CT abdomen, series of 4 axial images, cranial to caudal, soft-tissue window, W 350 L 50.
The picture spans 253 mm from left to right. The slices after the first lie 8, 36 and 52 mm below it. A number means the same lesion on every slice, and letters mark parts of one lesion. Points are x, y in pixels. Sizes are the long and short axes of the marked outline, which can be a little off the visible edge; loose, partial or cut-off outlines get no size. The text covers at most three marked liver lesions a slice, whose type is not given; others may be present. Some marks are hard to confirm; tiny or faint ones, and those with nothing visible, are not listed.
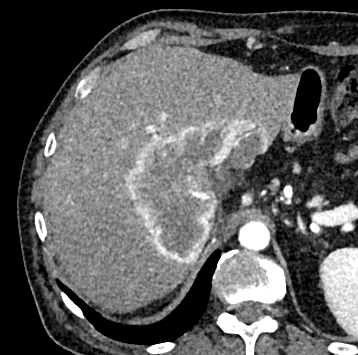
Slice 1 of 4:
(1) There is a large lesion in the liver. Its attenuation is heterogeneous, from about 25 to 110 HU. It could be a cluster of lesions or two adjacent lesions that have merged. Location on the image: (203, 161).
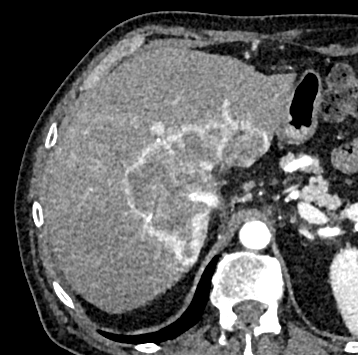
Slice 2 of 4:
This slice shows two marked areas that join into one lesion outside it. (1a) Large part, in the liver, at (160, 185). (1b) Heterogeneous part in the left hepatic lobe, subcapsular, at (241, 152). Part 1a's attenuation is heterogeneous, from about 40 to 110 HU. Its outline is notched, as when neighboring lesions touch.
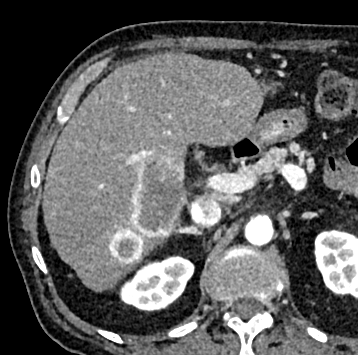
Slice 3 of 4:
Two focal liver lesions are marked on this slice. (1) Lesion mainly in the right lobe, at (162, 194). This slice passes near its lower end. (2) Hypoattenuating lesion, in the right lobe, toward the back, at (126, 247).
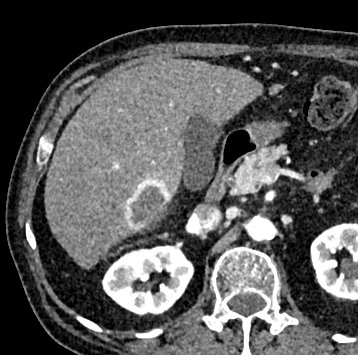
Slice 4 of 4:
(1) There is a hypoattenuating mass lesion in the right liver lobe. This slice passes near its lower end. Its attenuation is about 50 HU; the adjacent liver is about 75 HU. It is heterogeneous, ranging from about 25 to 85 HU. Location on the image: (150, 200).
Impression: These slices show two marked liver lesions in both lobes.